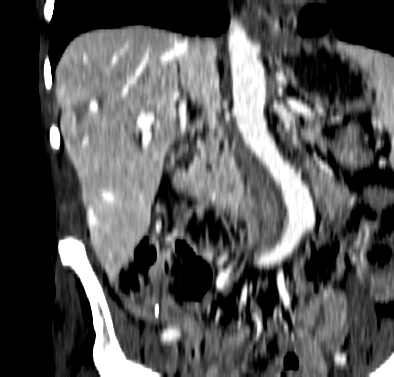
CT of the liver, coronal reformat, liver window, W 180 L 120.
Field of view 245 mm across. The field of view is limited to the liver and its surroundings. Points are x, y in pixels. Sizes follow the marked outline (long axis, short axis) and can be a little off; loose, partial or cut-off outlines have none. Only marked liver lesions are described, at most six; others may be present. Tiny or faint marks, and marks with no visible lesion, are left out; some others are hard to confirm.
Description: This plane shows a hypoattenuating focal lesion in the liver, about 12 by 9 mm. It is hypoattenuating to the liver parenchyma by about 40 HU (100 versus 140 HU). Position: (80, 111).
Summary: Hypoattenuating focal lesion, 1.2 cm, in the liver.